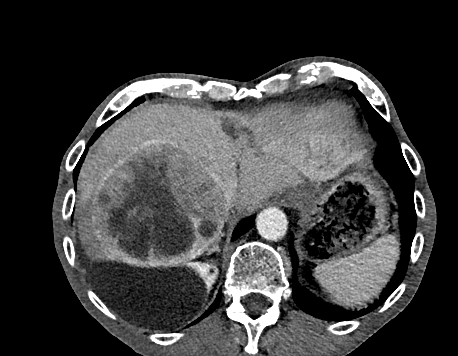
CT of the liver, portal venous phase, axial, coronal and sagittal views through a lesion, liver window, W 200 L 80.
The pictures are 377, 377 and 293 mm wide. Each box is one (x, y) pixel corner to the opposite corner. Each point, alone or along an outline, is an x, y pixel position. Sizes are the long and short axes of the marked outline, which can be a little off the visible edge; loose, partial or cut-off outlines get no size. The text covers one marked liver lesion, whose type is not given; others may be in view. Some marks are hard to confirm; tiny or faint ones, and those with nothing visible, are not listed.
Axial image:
A rounded hypoattenuating lesion is seen mostly in the right hepatic lobe; it measures about 111 x 98 mm on this slice. It is hypoattenuating to the liver parenchyma by about 35 HU (55 versus 90 HU). It is partially enhancing, ranging from about 20 to 90 HU. Location on the image: (91, 144) to (225, 265).
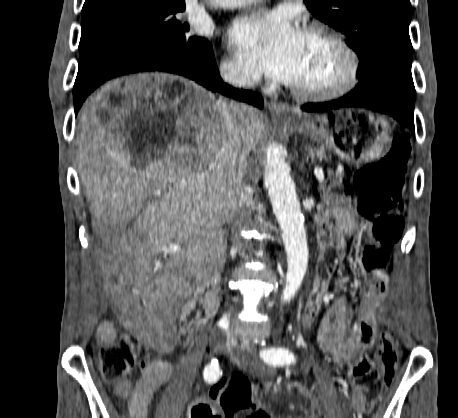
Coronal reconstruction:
110 x 86 mm. Location on the image: (93, 75) to (224, 177).
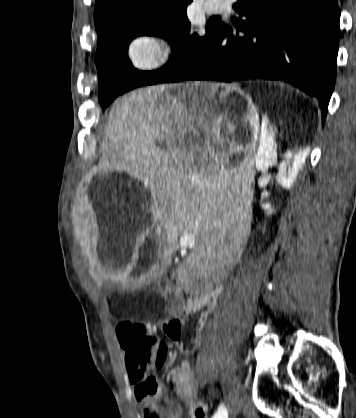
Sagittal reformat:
95 x 77 mm. Its bounding box is (154, 83) to (257, 174).
Conclusion: The lesion has a longest axial diameter of 111 mm over all slices, spans 88 mm from top to bottom and holds about 470 mL.